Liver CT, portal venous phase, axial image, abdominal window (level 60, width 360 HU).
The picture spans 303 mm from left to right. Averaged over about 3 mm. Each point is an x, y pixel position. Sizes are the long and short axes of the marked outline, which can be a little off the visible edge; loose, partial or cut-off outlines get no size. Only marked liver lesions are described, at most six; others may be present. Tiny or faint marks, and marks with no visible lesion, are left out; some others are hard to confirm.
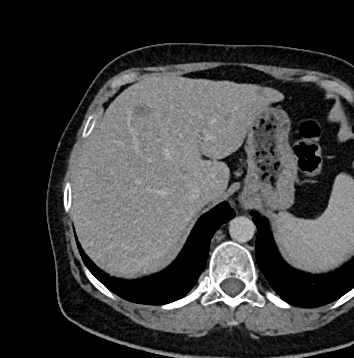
{"findings": "Two marked liver lesions are seen on this slice. (1) Oval poorly enhancing, hypoattenuating lesion, 1.5 x 1.1 cm, in the liver, at (140, 110). (2) Hypoattenuating focal lesion in the liver, at (183, 171). It is larger on the slices below.", "appearance": "Lesion 1 measures about 45 HU against about 80 HU in the liver around it.", "impression": "Two liver lesions, the largest 1.5 cm on this slice."}